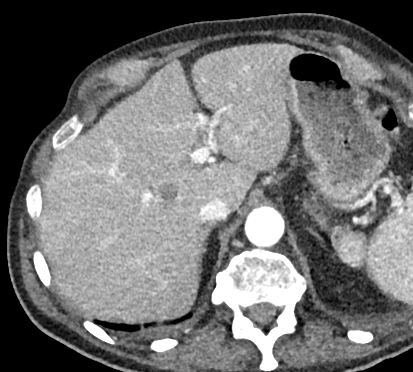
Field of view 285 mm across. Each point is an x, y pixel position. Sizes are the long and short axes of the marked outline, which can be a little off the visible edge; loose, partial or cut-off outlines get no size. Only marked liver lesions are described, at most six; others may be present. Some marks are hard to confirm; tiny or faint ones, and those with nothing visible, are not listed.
CT abdomen, transverse slice, soft-tissue window, W 400 L 40.
On this image: A round hypoattenuating focal lesion is seen in the right lobe; it measures about 12 x 11 mm on this slice. It is hypoattenuating to the liver parenchyma by about 60 HU (55 versus 115 HU). Its margin is well defined. Position: (169, 192).
Impression: Round hypoattenuating focal lesion in the right lobe, 1.2 cm on this slice.